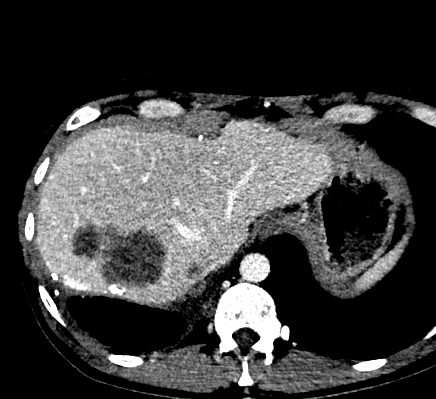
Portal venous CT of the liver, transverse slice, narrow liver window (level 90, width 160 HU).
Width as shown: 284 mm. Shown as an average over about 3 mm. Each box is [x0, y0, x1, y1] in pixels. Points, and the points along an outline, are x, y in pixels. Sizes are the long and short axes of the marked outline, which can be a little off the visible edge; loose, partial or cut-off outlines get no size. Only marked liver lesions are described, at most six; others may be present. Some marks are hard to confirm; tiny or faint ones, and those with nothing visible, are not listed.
This slice shows two marked liver lesions. (1) Hypoattenuating lesion, 62 by 41 mm, in the right lobe, within [73, 225, 164, 287]. (2) 8 mm hypoattenuating focal lesion in the liver, within [188, 265, 199, 275]. Lesion 1 measures about 50 HU against about 115 HU in the liver around it. It enhances only in part, measuring from about 30 to 90 HU. It is well circumscribed.